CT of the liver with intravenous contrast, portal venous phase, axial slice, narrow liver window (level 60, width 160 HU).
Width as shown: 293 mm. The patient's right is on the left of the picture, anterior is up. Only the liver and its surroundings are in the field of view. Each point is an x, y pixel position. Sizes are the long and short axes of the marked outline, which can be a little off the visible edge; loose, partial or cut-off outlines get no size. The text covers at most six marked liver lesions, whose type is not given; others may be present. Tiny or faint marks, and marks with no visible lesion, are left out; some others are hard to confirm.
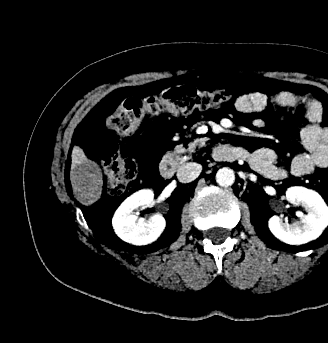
Findings: A lesion is seen in the right lobe, subcapsular. Position: (85, 177).
Conclusion: Lesion in the right lobe.